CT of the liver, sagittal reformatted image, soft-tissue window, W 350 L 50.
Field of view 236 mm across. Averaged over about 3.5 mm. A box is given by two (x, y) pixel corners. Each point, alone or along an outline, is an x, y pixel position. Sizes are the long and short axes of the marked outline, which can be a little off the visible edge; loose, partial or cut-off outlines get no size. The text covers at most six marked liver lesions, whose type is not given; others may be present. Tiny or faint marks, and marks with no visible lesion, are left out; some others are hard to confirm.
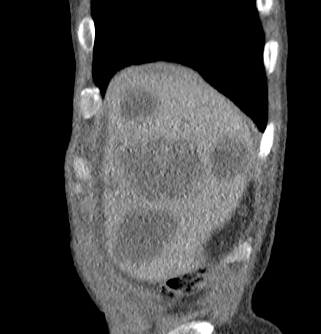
Description: This plane shows three marked areas that join into one lesion outside it. (1a) Large hypoattenuating part in the right liver lobe, at (160, 168). (1b) 33 by 29 mm rounded hypoattenuating part in the right lobe, posteriorly, within (209, 136)-(248, 180). (1c) Hypoattenuating part, 29 by 28 mm, in the right lobe, within (120, 86)-(157, 123). Part 1a is hypoattenuating to the liver parenchyma by about 40 HU (35 versus 75 HU). It could be a cluster of lesions or two adjacent lesions that have merged.